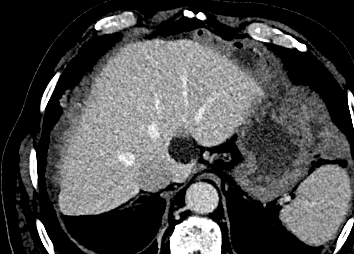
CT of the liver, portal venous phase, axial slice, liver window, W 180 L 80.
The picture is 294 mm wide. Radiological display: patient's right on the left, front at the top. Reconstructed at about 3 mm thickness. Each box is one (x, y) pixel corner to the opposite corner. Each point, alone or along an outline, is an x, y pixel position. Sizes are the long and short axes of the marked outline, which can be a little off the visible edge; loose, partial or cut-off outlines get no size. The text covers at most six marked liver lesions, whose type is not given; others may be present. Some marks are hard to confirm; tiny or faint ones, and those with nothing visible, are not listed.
There is a rounded hypoattenuating lesion in the liver, measuring about 25 x 24 mm. It is hypoattenuating to the liver parenchyma by about 90 HU (15 versus 105 HU). It is well circumscribed. Its edge follows 181,135 187,135 191,137 195,141 198,147 197,155 190,161 184,163 175,160 169,153 169,145 171,140.